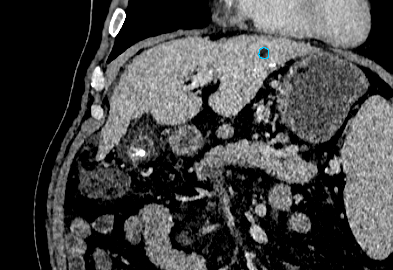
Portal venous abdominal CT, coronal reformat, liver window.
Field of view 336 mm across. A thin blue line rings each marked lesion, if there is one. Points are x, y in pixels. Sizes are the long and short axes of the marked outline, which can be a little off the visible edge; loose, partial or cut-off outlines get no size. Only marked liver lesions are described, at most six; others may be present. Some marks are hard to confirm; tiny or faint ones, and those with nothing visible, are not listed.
FINDINGS: A hypoattenuating lesion is seen in the left lobe; it measures about 9 mm on this plane. It is too small to characterize.
Summary: Hypoattenuating lesion in the left lobe, 9 mm on this plane.